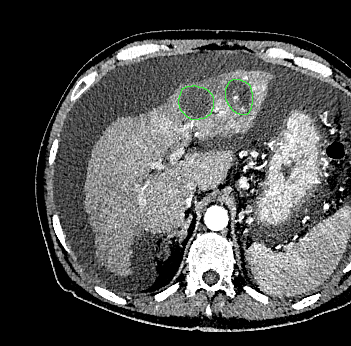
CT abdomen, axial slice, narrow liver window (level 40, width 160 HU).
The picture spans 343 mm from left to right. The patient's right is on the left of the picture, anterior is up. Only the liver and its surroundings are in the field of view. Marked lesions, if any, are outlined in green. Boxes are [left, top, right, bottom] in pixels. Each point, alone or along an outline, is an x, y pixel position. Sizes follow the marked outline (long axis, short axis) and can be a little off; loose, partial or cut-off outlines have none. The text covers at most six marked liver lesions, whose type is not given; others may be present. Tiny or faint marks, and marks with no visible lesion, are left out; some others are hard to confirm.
On this image: Two focal liver lesions are marked on this slice. (1) 3.5 x 3.1 cm hypoattenuating lesion in the left liver lobe, at (195, 102). (2) 3.5 x 2.6 cm ovoid hypoattenuating lesion in the left lobe, at (238, 94). Lesion 1 measures about 20 HU against about 50 HU in the liver around it.
Conclusion: Two liver lesions in the left lobe, the largest 3.5 cm on this slice.